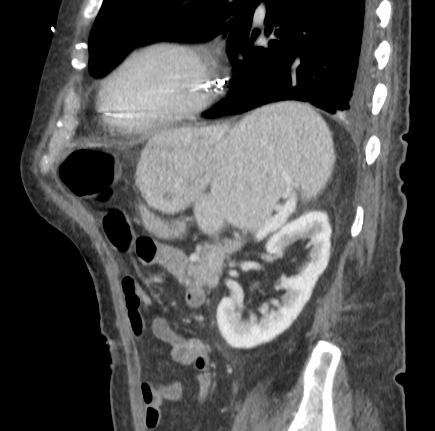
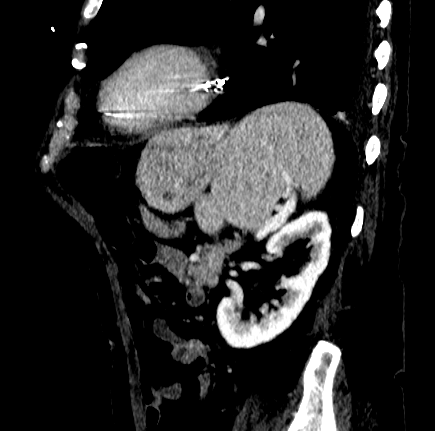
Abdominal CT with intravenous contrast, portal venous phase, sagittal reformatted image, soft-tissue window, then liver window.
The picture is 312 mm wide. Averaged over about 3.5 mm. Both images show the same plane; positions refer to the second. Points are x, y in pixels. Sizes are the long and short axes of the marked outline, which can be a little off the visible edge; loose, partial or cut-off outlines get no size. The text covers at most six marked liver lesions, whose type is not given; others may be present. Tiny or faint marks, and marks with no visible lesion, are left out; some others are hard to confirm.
A lesion with heterogeneous contrast enhancement is seen in the left liver lobe; it measures about 64 by 52 mm on this plane.